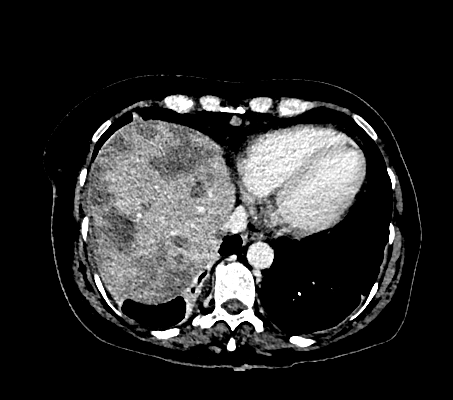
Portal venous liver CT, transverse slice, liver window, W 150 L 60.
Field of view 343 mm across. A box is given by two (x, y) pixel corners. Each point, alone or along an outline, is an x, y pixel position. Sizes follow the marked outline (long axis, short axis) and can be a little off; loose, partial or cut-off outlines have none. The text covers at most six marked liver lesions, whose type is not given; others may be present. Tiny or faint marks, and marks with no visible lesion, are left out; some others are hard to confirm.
On this image: There are at least three marked areas on this slice; they are parts of at least two liver lesions. (1a) Large hypoattenuating part mainly in the right lobe, at (163, 271). (1b) Large hypoattenuating part, in the liver, at (179, 155). (2) 1.2 x 1.0 cm rounded poorly enhancing, hypoattenuating lesion in the liver, within (172, 236)-(186, 248). Part 1a is hypoattenuating to the liver parenchyma by about 20 HU (55 versus 75 HU). Its outline is notched, as when neighboring lesions touch.
Conclusion: Multiple liver lesions in both lobes. All are hypoattenuating to the liver.